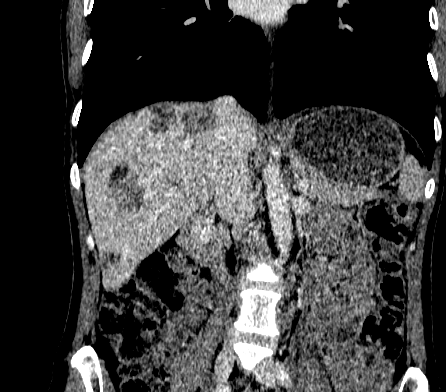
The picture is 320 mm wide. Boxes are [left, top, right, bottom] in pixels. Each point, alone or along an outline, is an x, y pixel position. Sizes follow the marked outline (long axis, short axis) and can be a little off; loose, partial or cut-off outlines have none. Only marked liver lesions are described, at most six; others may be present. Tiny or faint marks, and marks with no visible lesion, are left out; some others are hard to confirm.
CT abdomen with intravenous contrast, portal venous phase, coronal reformat, liver window.
- Findings: Three marked liver lesions are seen on this plane. (1) Lobulated hypoattenuating mass lesion, 48 by 22 mm overall, mostly in the right hepatic lobe, abutting the liver capsule, within [150, 102, 215, 133]. (2) Ovoid hypoattenuating lesion, 36 by 25 mm, in the right liver lobe, within [108, 165, 145, 212]. (3) 13 by 10 mm hypoattenuating, poorly enhancing focal lesion in the right hepatic lobe, within [103, 251, 118, 267].
- Appearance: Lesion 1 measures about 65 HU against about 105 HU in the liver around it. It could be a cluster of lesions or two adjacent lesions that have merged.
- Impression: Multiple liver lesions in the right lobe, up to 4.8 cm here. All are hypoattenuating to the liver.